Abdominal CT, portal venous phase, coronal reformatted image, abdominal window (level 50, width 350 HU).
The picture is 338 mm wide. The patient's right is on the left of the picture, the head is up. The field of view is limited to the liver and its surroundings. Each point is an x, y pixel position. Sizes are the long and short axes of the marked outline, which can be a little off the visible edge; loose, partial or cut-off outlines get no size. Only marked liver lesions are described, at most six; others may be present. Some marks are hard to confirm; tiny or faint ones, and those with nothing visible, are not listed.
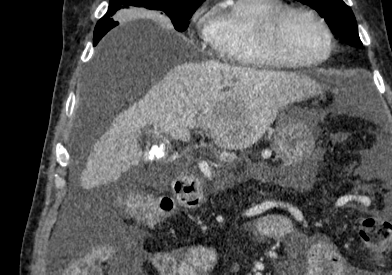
Description: A hypoattenuating lesion is seen in the left lobe; it measures about 44 by 37 mm on this plane. Its attenuation is about 65 HU; the adjacent liver is about 90 HU.
Conclusion: Hypoattenuating lesion in the left lobe, 4.4 cm on this plane.